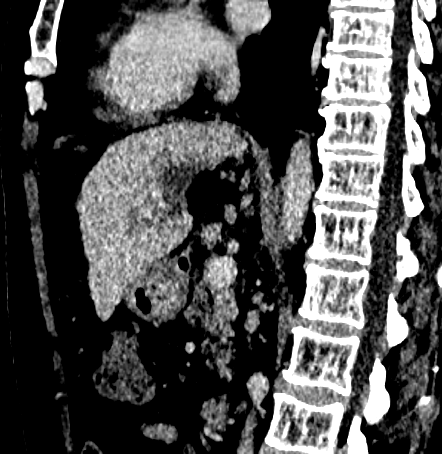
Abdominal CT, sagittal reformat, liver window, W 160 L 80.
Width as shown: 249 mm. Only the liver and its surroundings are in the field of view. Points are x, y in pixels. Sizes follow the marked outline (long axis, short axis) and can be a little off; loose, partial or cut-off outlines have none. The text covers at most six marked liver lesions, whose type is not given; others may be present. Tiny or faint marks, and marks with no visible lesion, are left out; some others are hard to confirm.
Findings: Hypoattenuating lesion in the left liver lobe, subcapsular. It is hypoattenuating to the liver parenchyma by about 35 HU (60 versus 95 HU). Its attenuation is heterogeneous, from about 20 to 110 HU. It could be a cluster of lesions or two adjacent lesions that have merged. It lies at (164, 203).
Conclusion: Hypoattenuating lesion in the left liver lobe.